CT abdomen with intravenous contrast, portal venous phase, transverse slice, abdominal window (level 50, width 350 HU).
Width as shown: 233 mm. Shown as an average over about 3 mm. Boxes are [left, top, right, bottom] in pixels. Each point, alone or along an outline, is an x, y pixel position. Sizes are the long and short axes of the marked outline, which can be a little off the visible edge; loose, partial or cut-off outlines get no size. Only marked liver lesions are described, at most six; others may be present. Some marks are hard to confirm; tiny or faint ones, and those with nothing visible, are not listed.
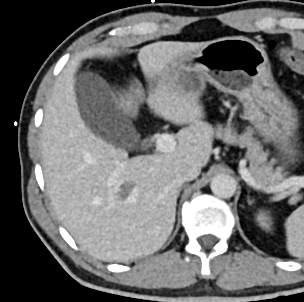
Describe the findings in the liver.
There is a poorly enhancing, hypoattenuating lesion in the right liver lobe, measuring about 1.6 x 1.0 cm.
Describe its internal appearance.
Its attenuation is about 55 HU; the adjacent liver is about 120 HU. It is well circumscribed.
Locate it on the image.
Its bounding box is [118, 182, 134, 198].